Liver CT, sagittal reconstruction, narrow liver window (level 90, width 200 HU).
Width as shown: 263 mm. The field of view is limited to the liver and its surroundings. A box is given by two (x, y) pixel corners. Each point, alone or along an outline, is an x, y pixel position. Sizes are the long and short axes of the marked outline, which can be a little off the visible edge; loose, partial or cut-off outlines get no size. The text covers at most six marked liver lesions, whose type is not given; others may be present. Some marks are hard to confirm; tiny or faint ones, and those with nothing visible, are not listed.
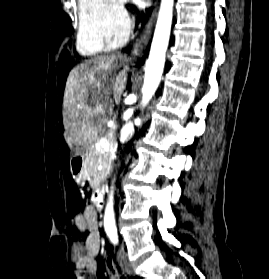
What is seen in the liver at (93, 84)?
Hypoattenuating mass in the liver, about 5.2 x 3.9 cm. It measures about 85 HU against about 110 HU in the liver around it. It is heterogeneous, ranging from about 55 to 120 HU.
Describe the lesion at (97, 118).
Hypoattenuating lesion in the liver, about 1.5 x 1.2 cm. It is hypoattenuating to the liver parenchyma by about 25 HU (80 versus 105 HU).